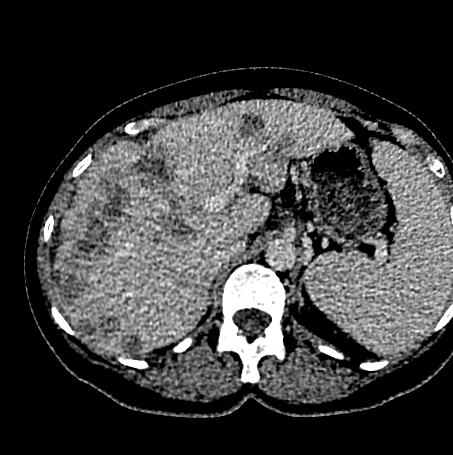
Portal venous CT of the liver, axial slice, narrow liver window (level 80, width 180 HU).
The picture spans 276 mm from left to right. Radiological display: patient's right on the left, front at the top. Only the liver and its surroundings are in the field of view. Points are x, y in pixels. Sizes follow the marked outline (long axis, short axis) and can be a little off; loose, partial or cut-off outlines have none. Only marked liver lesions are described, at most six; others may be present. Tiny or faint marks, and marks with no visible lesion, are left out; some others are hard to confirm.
On this image: This slice shows at least seven marked areas, which belong to at least five liver lesions. (1a) Hypoattenuating part, 8.4 x 2.6 cm overall, in the right lobe, at (99, 218). (1b) Rounded hypoattenuating part, 2.5 x 2.2 cm, in the liver, at (155, 167). (2) Round hypoattenuating, poorly enhancing lesion, in the left lobe, at (250, 126). It is larger on the slices above. (1c) Hypoattenuating, poorly enhancing part mainly in the right lobe, at (174, 225). (3) 1.2 x 1.1 cm hypoattenuating, poorly enhancing lesion in the right liver lobe, at (131, 344). (4) 1.3 x 1.0 cm oval hypoattenuating lesion in the right hepatic lobe, at (109, 324). Part 1a's attenuation is about 60 HU; the adjacent liver is about 85 HU. It is partially enhancing, ranging from about 30 to 90 HU. It could be a cluster of lesions or two adjacent lesions that have merged.
Summary: Multiple liver lesions in both lobes, up to 8.4 cm here. All are hypoattenuating to the liver.